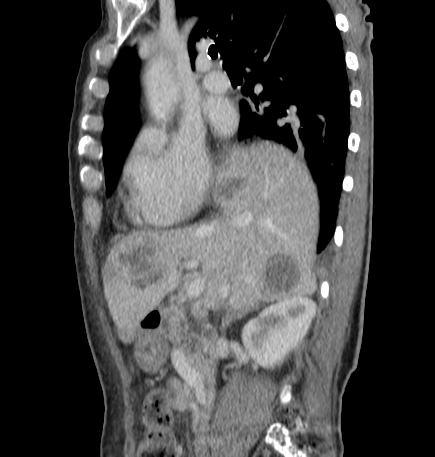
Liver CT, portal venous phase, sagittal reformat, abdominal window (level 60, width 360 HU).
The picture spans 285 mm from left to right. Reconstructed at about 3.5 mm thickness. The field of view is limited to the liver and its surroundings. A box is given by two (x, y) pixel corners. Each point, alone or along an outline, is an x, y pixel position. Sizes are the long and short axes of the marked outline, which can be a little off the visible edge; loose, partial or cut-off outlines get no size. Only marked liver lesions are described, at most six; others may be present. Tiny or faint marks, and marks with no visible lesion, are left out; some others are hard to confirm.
FINDINGS: This plane shows three marked liver lesions. (1) Hypoattenuating lesion in the liver, at (140, 257). (2) 28 x 26 mm round hypoattenuating, poorly enhancing lesion in the right hepatic lobe, toward the back, outline (276, 252) (283, 252) (284, 254) (291, 255) (298, 266) (299, 276) (296, 285) (291, 291) (284, 292) (283, 294) (277, 294) (276, 292) (271, 292) (266, 289) (261, 279) (265, 261) (270, 255) (275, 254). (3) Hypoattenuating, poorly enhancing lesion, 20 x 15 mm, in the right liver lobe, outline (224, 176) (241, 177) (244, 179) (244, 184) (241, 189) (238, 190) (230, 199) (222, 198) (216, 187) (218, 180). Lesion 1 is hypoattenuating to the liver parenchyma by about 40 HU (60 versus 100 HU). It enhances only in part, measuring from about 30 to 90 HU.
Impression: Multiple liver lesions. All are hypoattenuating to the liver.